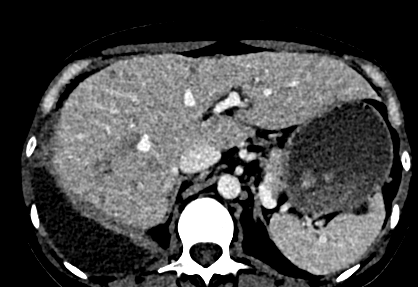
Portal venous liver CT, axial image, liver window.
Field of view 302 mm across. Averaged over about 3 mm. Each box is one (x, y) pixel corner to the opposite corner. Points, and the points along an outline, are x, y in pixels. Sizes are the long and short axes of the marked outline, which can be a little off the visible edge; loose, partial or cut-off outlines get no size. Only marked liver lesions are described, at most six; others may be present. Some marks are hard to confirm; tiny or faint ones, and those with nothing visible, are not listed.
- Findings: Hypoattenuating focal lesion in the liver, about 6 mm. It is too small to characterize.
- Position: It lies within (109, 70) to (116, 77).
- Impression: Hypoattenuating focal lesion in the liver, 6 mm on this slice.